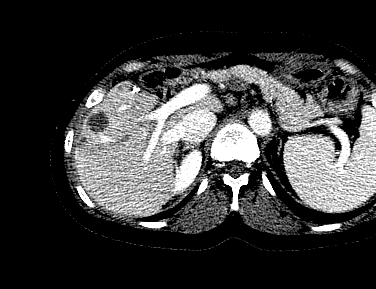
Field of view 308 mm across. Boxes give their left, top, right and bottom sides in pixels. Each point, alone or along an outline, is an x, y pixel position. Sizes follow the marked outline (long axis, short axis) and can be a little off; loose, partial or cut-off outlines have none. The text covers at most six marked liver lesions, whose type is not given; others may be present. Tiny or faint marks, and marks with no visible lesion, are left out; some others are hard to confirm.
Portal venous CT of the liver, transverse slice, liver window.
{"findings": "Hypoattenuating, poorly enhancing focal lesion in the right hepatic lobe, about 1.8 x 1.7 cm.", "appearance": "It is hypoattenuating to the liver parenchyma by about 65 HU (50 versus 115 HU). It is well defined.", "position": "It lies within left=87, top=112, right=108, bottom=132.", "impression": "Hypoattenuating, poorly enhancing focal lesion in the right hepatic lobe, 1.8 cm on this slice."}